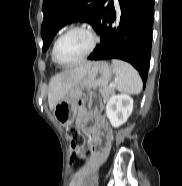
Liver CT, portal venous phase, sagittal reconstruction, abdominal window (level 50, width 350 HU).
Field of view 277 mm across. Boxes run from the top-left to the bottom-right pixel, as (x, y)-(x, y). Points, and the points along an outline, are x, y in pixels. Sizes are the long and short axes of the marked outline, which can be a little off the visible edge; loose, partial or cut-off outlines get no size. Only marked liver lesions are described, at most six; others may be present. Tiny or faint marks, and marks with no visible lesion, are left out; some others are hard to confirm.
On this image: Oval hypoattenuating lesion in the left lobe, about 27 by 19 mm. It measures about 90 HU against about 110 HU in the liver around it. Its outline runs through (71, 68) (72, 68) (72, 69) (74, 71) (74, 75) (73, 76) (73, 78) (71, 82) (69, 83) (63, 83) (62, 82) (62, 79) (61, 78) (61, 76) (63, 72) (67, 70) (70, 70).
Impression: Oval hypoattenuating lesion, 2.7 cm, in the left lobe.